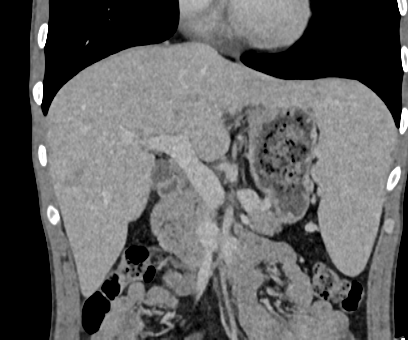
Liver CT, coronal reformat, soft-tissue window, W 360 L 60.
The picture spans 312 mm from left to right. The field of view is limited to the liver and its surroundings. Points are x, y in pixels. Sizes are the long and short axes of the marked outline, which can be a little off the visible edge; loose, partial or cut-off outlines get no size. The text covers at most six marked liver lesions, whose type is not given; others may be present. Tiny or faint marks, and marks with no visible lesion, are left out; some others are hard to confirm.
{"findings": "Hypoattenuating focal lesion in the right liver lobe, about 20 by 9 mm.", "appearance": "Its attenuation is about 75 HU; the adjacent liver is about 95 HU.", "position": "(76, 174).", "impression": "Hypoattenuating focal lesion, 2.0 cm, in the right liver lobe."}